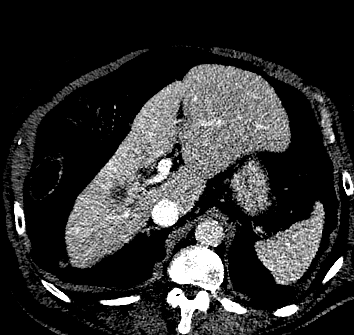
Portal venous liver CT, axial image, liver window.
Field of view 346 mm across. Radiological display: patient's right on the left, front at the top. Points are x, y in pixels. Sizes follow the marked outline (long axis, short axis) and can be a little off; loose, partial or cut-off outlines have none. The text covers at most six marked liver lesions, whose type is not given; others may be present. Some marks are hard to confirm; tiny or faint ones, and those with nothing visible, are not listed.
This slice shows a poorly enhancing, hypoattenuating focal lesion in the liver. It is larger on the slices above. Its attenuation is about 50 HU; the adjacent liver is about 100 HU. Position: (119, 193).